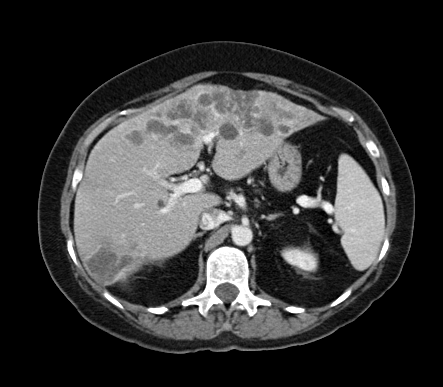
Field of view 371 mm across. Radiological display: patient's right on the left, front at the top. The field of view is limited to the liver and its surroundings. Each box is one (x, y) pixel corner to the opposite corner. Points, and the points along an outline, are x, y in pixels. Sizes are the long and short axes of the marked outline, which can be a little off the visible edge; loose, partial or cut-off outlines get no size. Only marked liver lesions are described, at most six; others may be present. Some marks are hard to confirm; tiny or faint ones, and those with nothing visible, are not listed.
Liver CT, transverse slice, soft-tissue window.
FINDINGS: There are four marked areas on this slice; they are parts of three liver lesions. (1a) Large lobulated hypoattenuating part, mostly in the left hepatic lobe, subcapsular, at (187, 119). (2) Hypoattenuating lesion, 4.6 x 3.6 cm, in the right liver lobe, toward the back, subcapsular, within (85, 241) to (138, 284). (1b) 1.4 x 1.2 cm hypoattenuating part in the liver, within (127, 131) to (142, 144). (3) Hypoattenuating lesion, 0.4 cm, in the right lobe, within (158, 201) to (162, 205). At this size, lesion 3 is too small to characterize. Part 1a is hypoattenuating to the liver parenchyma by about 40 HU (65 versus 105 HU). Its attenuation is heterogeneous, from about 15 to 120 HU. It could be a cluster of lesions or two adjacent lesions that have merged.
Summary: Multiple liver lesions in both lobes. All are hypoattenuating to the liver.